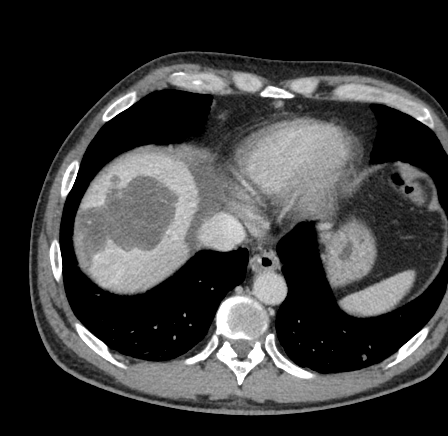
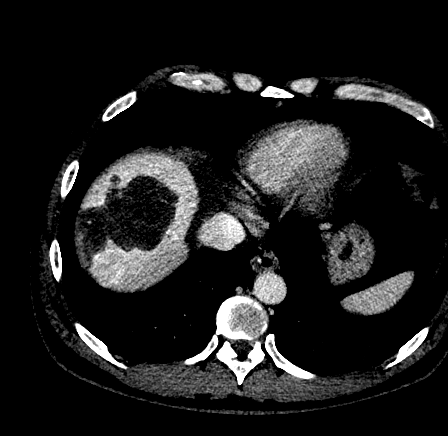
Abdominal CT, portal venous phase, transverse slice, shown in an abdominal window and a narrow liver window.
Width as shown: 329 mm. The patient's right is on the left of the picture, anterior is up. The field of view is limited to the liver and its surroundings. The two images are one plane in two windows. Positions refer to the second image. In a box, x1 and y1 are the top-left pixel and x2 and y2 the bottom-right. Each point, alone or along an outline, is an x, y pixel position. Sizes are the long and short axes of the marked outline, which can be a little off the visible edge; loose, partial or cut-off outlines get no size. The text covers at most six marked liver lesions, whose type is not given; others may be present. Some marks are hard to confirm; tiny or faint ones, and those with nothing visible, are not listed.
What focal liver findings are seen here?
There is a hypoattenuating lesion mostly in the right hepatic lobe, measuring about 8.0 x 6.0 cm overall.
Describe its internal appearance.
It is hypoattenuating to the liver parenchyma by about 100 HU (30 versus 130 HU). Its outline is notched, as when neighboring lesions touch. It is well circumscribed.
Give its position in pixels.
Position: x1=78 y1=175 x2=177 y2=254.